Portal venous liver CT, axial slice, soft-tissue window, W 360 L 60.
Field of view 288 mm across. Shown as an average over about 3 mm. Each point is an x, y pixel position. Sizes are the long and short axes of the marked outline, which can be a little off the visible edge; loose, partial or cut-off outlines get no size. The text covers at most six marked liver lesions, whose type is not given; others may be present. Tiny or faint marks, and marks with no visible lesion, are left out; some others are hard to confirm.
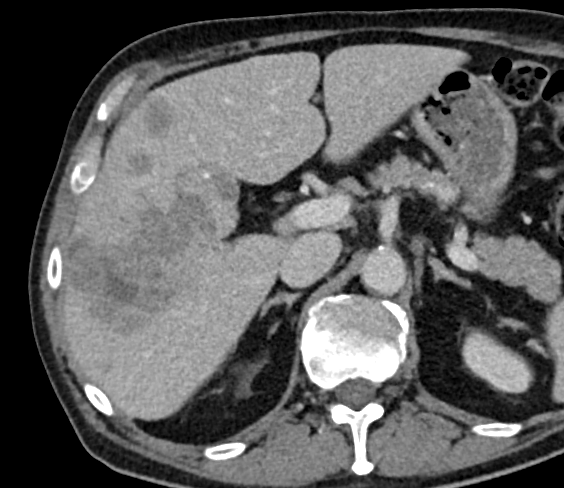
There are three marked areas on this slice; they are parts of two liver lesions. (1a) Large hypoattenuating part in the right lobe, at (126, 280). (2) Hypoattenuating focal lesion, 2.0 x 1.5 cm, in the right lobe, toward the front, at (158, 118). (1b) 1.3 x 1.2 cm rounded hypoattenuating part in the right liver lobe, anteriorly, at (139, 164). Part 1a's attenuation is about 70 HU; the adjacent liver is about 105 HU. It shows heterogeneous contrast enhancement, from about 40 to 100 HU. It may consist of adjoining lesions.